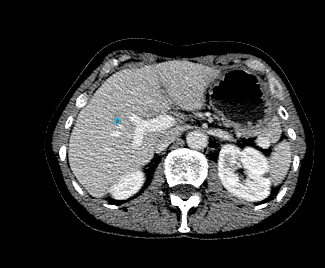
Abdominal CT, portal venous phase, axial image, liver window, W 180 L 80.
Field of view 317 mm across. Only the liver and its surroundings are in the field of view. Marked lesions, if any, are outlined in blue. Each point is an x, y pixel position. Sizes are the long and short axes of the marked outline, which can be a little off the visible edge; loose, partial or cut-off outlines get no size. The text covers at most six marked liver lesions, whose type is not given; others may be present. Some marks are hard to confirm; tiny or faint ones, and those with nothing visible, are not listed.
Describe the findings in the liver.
There is a hypoattenuating lesion in the right hepatic lobe, measuring about 4 mm. At this size it is too small to characterize.